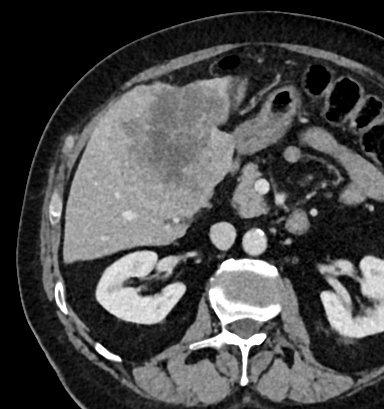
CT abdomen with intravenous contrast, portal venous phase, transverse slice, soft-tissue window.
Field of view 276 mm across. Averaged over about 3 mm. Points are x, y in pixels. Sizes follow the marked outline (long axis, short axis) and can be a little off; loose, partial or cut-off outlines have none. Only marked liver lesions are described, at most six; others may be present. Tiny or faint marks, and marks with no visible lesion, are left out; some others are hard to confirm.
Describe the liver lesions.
Large hypoattenuating mass lesion in the liver.
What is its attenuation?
Its attenuation is about 55 HU; the adjacent liver is about 100 HU. It enhances only in part, measuring from about 25 to 90 HU.
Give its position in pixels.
Position: (167, 145).